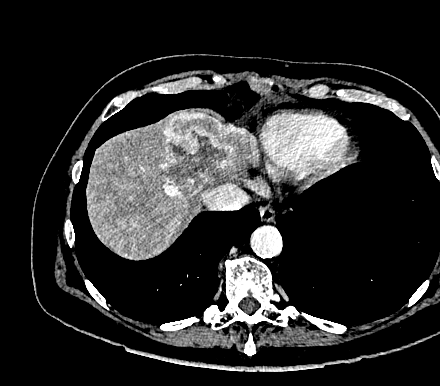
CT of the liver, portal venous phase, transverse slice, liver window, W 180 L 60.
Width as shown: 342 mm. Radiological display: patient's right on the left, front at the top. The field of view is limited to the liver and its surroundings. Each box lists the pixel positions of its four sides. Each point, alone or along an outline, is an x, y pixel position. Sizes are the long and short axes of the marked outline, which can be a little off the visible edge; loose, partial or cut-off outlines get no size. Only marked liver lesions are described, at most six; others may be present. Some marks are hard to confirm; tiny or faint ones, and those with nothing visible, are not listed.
Findings: Large lesion with heterogeneous enhancement in the liver. It is partially enhancing, ranging from about 35 to 110 HU. Location on the image: (204, 155).
Summary: Large lesion with heterogeneous enhancement in the liver on this slice.